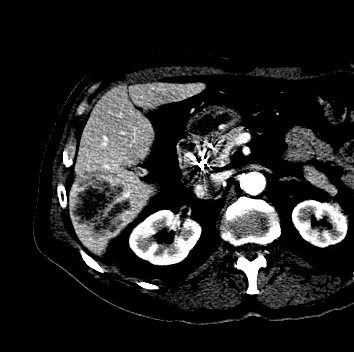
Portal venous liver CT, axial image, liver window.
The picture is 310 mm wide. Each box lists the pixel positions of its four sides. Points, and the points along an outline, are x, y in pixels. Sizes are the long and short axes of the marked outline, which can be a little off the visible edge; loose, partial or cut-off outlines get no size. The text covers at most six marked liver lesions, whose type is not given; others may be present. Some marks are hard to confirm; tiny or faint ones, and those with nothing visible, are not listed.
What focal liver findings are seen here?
There is a hypoattenuating lesion in the right liver lobe, measuring about 5.6 x 4.9 cm.
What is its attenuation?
Its attenuation is about 55 HU; the adjacent liver is about 120 HU. It is partially enhancing, ranging from about 20 to 100 HU.
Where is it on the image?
Its edge follows (94, 172) (100, 173) (112, 185) (120, 185) (123, 189) (122, 197) (127, 199) (130, 205) (129, 208) (120, 215) (121, 222) (118, 227) (114, 231) (103, 235) (96, 235) (88, 226) (79, 223) (74, 217) (72, 211) (76, 196) (81, 189) (79, 184) (81, 178) (85, 174).